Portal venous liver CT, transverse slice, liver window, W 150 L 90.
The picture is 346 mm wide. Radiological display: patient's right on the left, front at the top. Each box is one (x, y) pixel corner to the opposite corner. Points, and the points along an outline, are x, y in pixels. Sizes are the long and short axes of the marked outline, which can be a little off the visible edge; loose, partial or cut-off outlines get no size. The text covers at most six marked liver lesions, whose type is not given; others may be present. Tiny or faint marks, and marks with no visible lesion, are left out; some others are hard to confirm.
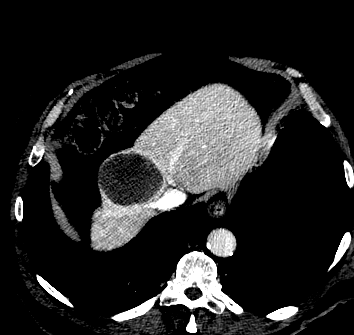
On this image: There is a hypoattenuating lesion in the liver, abutting the liver capsule, measuring about 64 x 52 mm. Its attenuation is about 35 HU; the adjacent liver is about 120 HU. It is well circumscribed. Its edge follows 127,153 134,153 140,155 150,161 159,171 162,178 161,186 153,199 140,203 122,205 114,203 111,201 106,197 101,190 98,179 99,170 101,166 111,157 118,154 126,154.
Summary: Hypoattenuating lesion, 6.4 cm, in the liver.